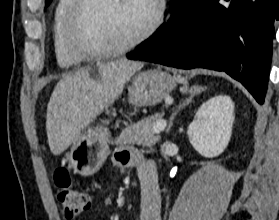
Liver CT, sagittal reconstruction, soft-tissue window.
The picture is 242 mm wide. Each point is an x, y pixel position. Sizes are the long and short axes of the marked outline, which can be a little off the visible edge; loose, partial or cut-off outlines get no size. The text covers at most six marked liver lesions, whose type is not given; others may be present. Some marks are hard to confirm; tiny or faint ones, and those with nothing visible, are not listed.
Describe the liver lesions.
There is a hypoattenuating lesion in the left liver lobe, measuring about 16 by 10 mm.
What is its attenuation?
Its attenuation is about 5 HU; the adjacent liver is about 85 HU. It is well defined.